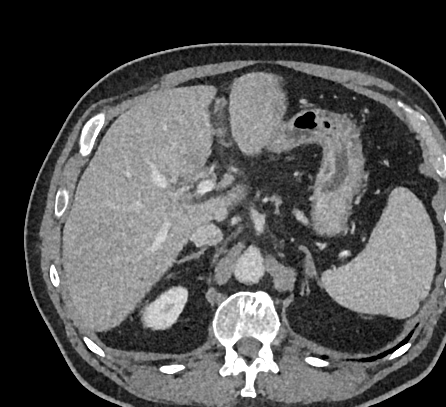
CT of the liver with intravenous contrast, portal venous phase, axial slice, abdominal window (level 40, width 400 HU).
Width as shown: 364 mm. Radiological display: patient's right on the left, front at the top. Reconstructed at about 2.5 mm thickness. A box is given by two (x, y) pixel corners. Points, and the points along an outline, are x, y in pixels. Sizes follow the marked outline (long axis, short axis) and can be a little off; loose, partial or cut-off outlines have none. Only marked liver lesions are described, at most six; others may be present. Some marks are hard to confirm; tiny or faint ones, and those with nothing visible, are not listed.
- Findings: This slice shows two marked liver lesions. (1) Hypoattenuating lesion, in the liver, at (193, 160). It is larger on the slices above. (2) Hypoattenuating lesion, in the left hepatic lobe, subcapsular, at (279, 106). It is larger on the slices above.
- Appearance: Lesion 1 is hypoattenuating to the liver parenchyma by about 20 HU (65 versus 85 HU).
- Impression: Two liver lesions on this slice.